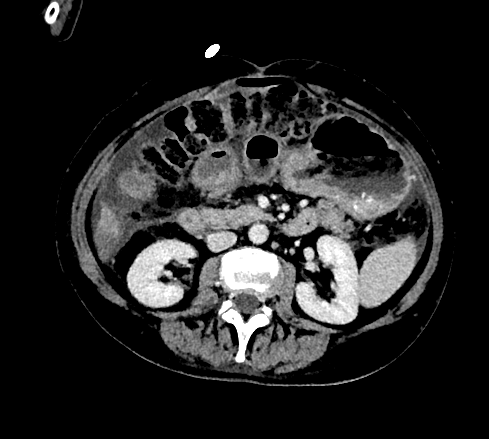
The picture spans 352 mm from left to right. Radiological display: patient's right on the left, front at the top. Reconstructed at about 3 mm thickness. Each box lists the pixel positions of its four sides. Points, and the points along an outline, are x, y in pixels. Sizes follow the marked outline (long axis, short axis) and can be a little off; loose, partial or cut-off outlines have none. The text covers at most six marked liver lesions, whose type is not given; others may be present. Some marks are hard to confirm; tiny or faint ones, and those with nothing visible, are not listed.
Liver CT, axial slice, liver window, W 200 L 50.
A focal lesion is seen in the right liver lobe. It is larger on the slices above. Location on the image: (106, 244).